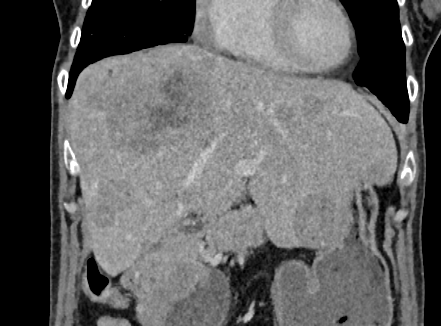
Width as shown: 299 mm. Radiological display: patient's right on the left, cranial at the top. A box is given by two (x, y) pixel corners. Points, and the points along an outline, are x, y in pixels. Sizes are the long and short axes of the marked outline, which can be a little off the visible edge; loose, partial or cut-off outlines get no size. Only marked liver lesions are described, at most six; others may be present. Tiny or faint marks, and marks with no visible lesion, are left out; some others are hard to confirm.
Portal venous CT of the liver, coronal reformat, soft-tissue window, W 360 L 60.
There are five marked areas on this plane; they are parts of four liver lesions. (1a) Large lobulated hypoattenuating part in the liver, at (176, 107). (2) 38 by 35 mm rounded hypoattenuating mass lesion in the left hepatic lobe, within (293, 193)-(345, 245). (1b) 34 by 19 mm hypoattenuating part in the right lobe, within (92, 183)-(129, 226). (3) Hypoattenuating lesion, 32 by 16 mm overall, in the left hepatic lobe, within (277, 97)-(322, 120). (4) 13 by 11 mm rounded hypoattenuating lesion in the left liver lobe, within (368, 164)-(385, 179). Part 1a is hypoattenuating to the liver parenchyma by about 25 HU (70 versus 95 HU). It enhances only in part, measuring from about 35 to 95 HU. It could be a cluster of lesions or two adjacent lesions that have merged.